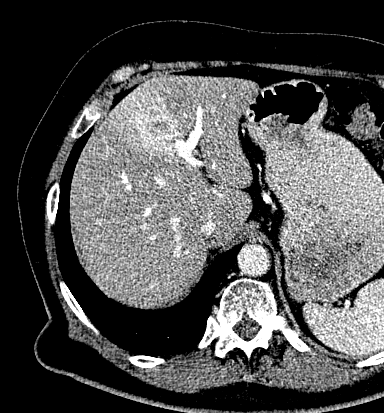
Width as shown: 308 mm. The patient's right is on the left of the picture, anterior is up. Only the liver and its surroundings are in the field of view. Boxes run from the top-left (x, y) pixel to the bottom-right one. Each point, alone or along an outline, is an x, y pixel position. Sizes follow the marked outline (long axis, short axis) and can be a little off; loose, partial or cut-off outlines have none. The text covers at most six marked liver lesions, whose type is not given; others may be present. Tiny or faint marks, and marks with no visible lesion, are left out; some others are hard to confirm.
CT of the upper abdomen, portal venous phase, transverse slice, narrow liver window (level 60, width 200 HU).
A hyperattenuating lesion is seen in the liver. It is hyperattenuating to the liver parenchyma by about 20 HU (115 versus 95 HU). Position: (152, 132).